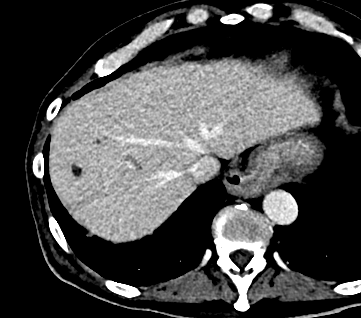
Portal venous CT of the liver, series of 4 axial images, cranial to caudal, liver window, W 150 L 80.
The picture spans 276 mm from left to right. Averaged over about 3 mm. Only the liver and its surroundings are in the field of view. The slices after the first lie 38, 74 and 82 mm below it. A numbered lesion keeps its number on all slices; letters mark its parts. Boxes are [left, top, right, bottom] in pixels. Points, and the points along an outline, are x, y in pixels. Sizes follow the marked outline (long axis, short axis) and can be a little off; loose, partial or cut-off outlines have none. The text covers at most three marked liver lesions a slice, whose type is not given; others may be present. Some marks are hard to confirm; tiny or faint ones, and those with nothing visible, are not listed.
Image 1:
(1) A hypoattenuating lesion is seen in the right lobe; it measures about 9 mm on this slice. Position: [72, 165, 81, 175].
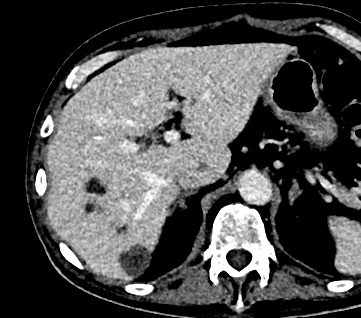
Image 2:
Five marked liver lesions are seen on this slice. (2) Poorly enhancing, hypoattenuating lesion, 25 by 23 mm, in the right hepatic lobe, posteriorly, subcapsular, within [118, 245, 150, 275]. (3) Oval hypoattenuating focal lesion, 17 by 12 mm, in the right hepatic lobe, within [85, 178, 105, 194]. (4) Hypoattenuating lesion in the right hepatic lobe, at (90, 207). It is larger on the slices above. Lesion 2 measures about 40 HU against about 105 HU in the liver around it.
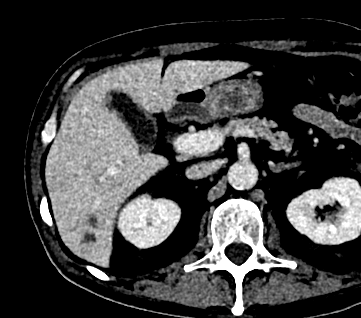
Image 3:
This slice shows two marked liver lesions. (5) 10 by 8 mm hypoattenuating focal lesion in the right lobe, posteriorly, within [83, 233, 95, 243]. (6) 8 by 6 mm hypoattenuating focal lesion in the right lobe, posteriorly, within [89, 216, 96, 225]. Lesion 5's attenuation is about 40 HU; the adjacent liver is about 100 HU. It is well circumscribed.
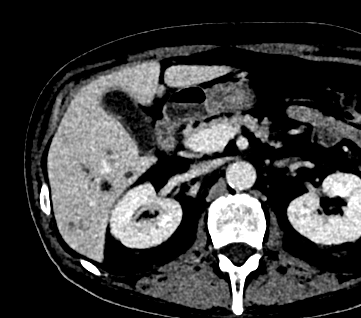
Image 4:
This slice shows at least two marked liver lesions. (7) 10 by 9 mm rounded hypoattenuating lesion in the right liver lobe, within [100, 180, 111, 191]. (8) 7 mm hypoattenuating lesion in the right hepatic lobe, within [125, 171, 132, 177]. At this size, lesion 8 is too small to characterize. Lesion 7's attenuation is about 20 HU; the adjacent liver is about 100 HU. It is well circumscribed.
Conclusion: The scan holds more than 15 marked liver lesions. The largest has a longest axial diameter of 25 mm over all slices, spans 23 mm from top to bottom and holds about 6.6 mL.